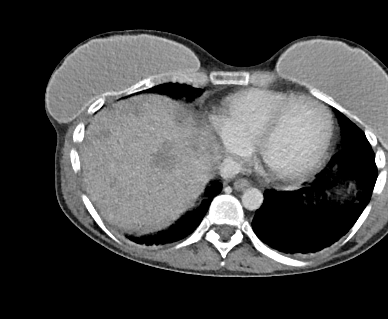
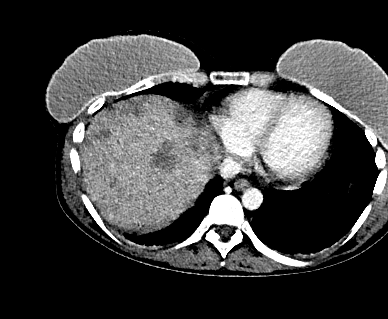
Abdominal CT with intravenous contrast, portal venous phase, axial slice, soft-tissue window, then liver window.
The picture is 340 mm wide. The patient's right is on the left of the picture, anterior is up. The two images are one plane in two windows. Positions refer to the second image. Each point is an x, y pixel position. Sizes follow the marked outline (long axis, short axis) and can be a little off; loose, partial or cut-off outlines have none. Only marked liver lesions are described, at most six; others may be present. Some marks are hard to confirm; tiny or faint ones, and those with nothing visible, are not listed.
Findings: At least four marked liver lesions are seen on this slice. (1) 28 by 24 mm hypoattenuating lesion mainly in the right lobe, at (167, 158). (2) Ovoid poorly enhancing, hypoattenuating focal lesion, in the liver, at (182, 117). It is larger on the slices below. (3) Hypoattenuating lesion, 13 by 8 mm, in the right liver lobe, at (104, 133). (4) 11 by 8 mm hypoattenuating focal lesion in the right liver lobe, at (135, 107). Lesion 1 is hypoattenuating to the liver parenchyma by about 25 HU (60 versus 85 HU).
IMPRESSION: Multiple liver lesions, up to 2.8 cm here. All are hypoattenuating to the liver.